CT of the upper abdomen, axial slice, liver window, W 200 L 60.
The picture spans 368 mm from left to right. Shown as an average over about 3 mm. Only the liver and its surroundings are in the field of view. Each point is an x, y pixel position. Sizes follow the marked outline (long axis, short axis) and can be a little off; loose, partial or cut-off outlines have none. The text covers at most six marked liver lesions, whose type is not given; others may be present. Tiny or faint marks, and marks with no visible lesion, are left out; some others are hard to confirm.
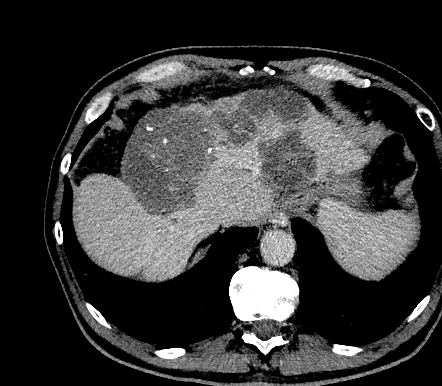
- Findings: There is a large hypoattenuating lesion in the liver.
- Appearance: Its attenuation is about 40 HU; the adjacent liver is about 80 HU. It may consist of adjoining lesions.
- Position: It lies at (169, 151).
- Impression: Large hypoattenuating lesion in the liver.